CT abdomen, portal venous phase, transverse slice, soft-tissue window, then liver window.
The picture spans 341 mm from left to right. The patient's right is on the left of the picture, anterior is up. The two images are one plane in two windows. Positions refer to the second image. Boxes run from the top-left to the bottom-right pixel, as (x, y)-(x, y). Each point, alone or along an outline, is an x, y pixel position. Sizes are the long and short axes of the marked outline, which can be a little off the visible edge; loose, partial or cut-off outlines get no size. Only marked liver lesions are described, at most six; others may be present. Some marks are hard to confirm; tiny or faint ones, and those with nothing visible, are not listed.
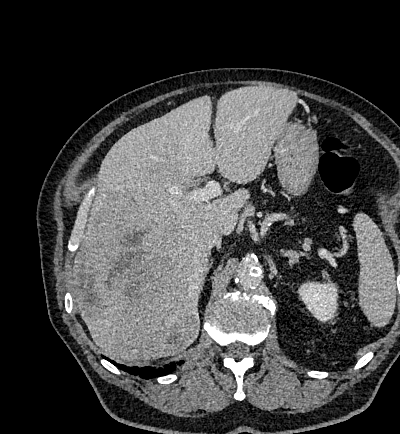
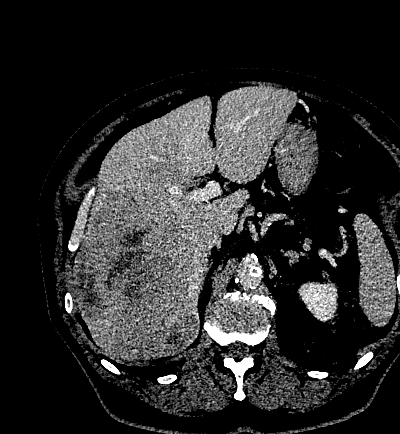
FINDINGS: Large mildly hypoattenuating lesion mainly in the right lobe. It measures about 75 HU against about 90 HU in the liver around it. Location on the image: (134, 298).
Conclusion: Large mildly hypoattenuating lesion mainly in the right lobe.